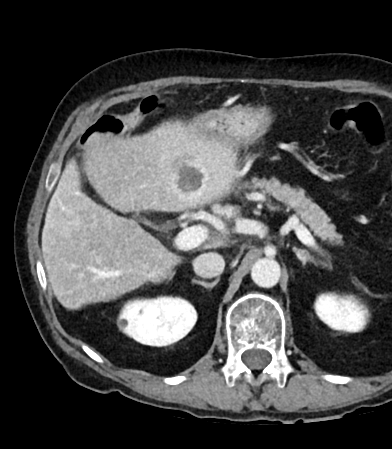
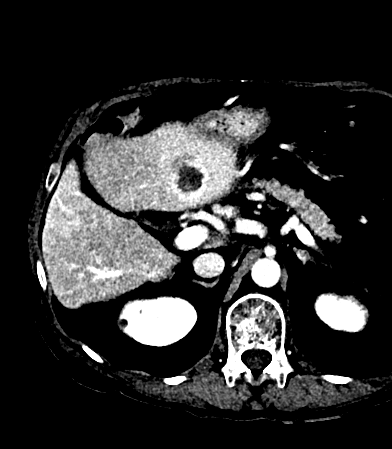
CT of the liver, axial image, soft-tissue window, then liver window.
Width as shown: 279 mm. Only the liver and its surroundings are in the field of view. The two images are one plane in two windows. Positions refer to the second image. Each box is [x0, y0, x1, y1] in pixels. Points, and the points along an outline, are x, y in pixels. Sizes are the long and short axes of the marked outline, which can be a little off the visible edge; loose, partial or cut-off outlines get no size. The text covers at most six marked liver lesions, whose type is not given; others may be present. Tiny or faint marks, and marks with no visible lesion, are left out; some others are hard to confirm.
Round hypoattenuating focal lesion in the liver, about 21 x 20 mm. It is hypoattenuating to the liver parenchyma by about 90 HU (55 versus 145 HU). It is well circumscribed. Its bounding box is [177, 165, 202, 192].